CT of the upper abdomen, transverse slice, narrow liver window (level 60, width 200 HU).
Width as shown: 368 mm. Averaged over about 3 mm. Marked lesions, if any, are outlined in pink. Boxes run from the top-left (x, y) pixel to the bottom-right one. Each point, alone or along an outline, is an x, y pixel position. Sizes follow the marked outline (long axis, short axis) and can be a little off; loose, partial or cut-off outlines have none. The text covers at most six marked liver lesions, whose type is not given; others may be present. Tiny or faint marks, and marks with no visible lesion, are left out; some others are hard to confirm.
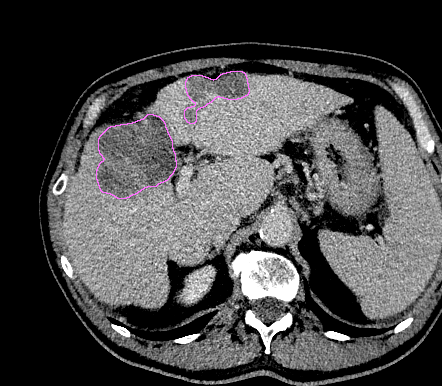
One marked liver lesion appears as two separate parts on this slice. (1a) Hypoattenuating part, 77 by 65 mm, mostly in the right hepatic lobe, at (137, 155). (1b) Hypoattenuating part mostly in the left hepatic lobe, subcapsular, 61 by 26 mm overall, at (201, 90). Part 1a measures about 45 HU against about 80 HU in the liver around it.